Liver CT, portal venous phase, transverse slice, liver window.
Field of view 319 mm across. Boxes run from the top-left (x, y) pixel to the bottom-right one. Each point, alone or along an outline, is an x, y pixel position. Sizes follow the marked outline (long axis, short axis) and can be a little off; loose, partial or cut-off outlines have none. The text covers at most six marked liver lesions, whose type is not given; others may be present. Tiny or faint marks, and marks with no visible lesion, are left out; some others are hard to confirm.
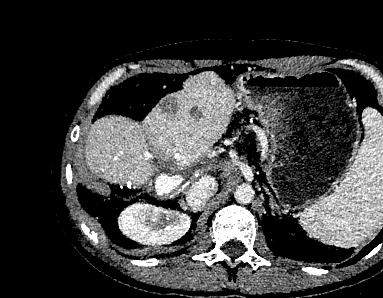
Two focal liver lesions are marked on this slice. (1) Rounded hypoattenuating focal lesion, 17 x 17 mm, in the liver, subcapsular, within (159, 96) to (178, 115). (2) Hypoattenuating lesion, 11 x 10 mm, in the liver, within (189, 107) to (202, 118). Lesion 1's attenuation is about 65 HU; the adjacent liver is about 100 HU.